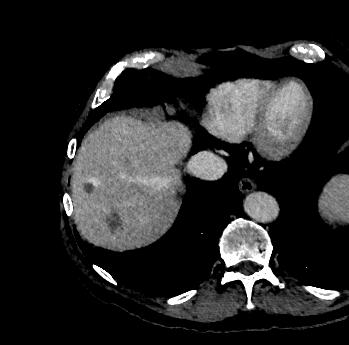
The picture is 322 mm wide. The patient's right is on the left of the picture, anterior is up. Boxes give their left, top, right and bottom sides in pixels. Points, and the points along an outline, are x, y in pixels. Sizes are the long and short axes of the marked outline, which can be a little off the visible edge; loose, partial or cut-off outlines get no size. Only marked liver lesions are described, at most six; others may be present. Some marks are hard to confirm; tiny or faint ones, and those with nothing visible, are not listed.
Abdominal CT with intravenous contrast, portal venous phase, axial slice, narrow liver window (level 100, width 200 HU).
This slice shows three marked liver lesions. (1) 1.8 x 1.6 cm rounded hypoattenuating lesion in the right lobe, posteriorly, outline (113, 211) (115, 211) (120, 216) (122, 221) (121, 227) (115, 230) (111, 230) (106, 224) (106, 217). (2) 0.9 cm hypoattenuating lesion in the right hepatic lobe, outline (87, 183) (92, 185) (92, 190) (89, 192) (84, 189) (84, 185). (3) Oval hypoattenuating focal lesion, in the right liver lobe, abutting the liver capsule, at (179, 193). It is larger on the slices below. Lesion 1 measures about 60 HU against about 100 HU in the liver around it.